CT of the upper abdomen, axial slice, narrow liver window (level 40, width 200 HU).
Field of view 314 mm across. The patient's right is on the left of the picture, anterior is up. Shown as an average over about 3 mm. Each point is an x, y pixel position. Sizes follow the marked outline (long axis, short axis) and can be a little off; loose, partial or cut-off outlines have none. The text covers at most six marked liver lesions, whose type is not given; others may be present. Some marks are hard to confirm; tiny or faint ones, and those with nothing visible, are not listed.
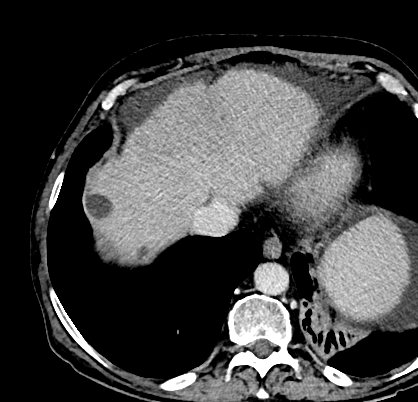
Two focal liver lesions are marked on this slice. (1) Rounded hypoattenuating focal lesion in the right lobe, at (99, 207). It is larger on the slices below. (2) Hypoattenuating focal lesion, 0.6 cm, in the right liver lobe, at (143, 251). Lesion 2 is too small to characterize. Lesion 1's attenuation is about 5 HU; the adjacent liver is about 70 HU. Its margin is well defined.